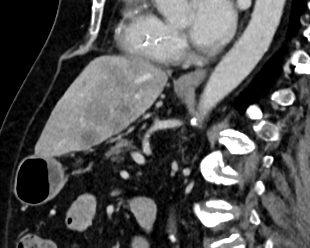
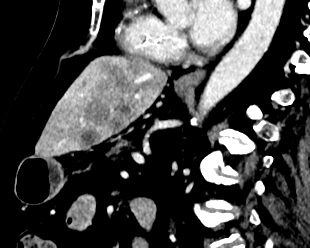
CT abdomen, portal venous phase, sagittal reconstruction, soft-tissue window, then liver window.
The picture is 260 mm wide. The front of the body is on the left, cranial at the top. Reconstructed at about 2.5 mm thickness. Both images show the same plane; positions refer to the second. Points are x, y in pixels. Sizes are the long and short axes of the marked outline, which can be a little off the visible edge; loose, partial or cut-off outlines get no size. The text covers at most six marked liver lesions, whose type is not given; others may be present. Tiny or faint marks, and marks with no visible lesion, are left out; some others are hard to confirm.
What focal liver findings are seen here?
There is a large faintly hypoattenuating lesion in the left lobe.
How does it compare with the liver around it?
Its attenuation is about 85 HU; the adjacent liver is about 100 HU. It enhances unevenly, from about 55 to 110 HU. It may consist of adjoining lesions.
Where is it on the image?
It lies at (107, 104).